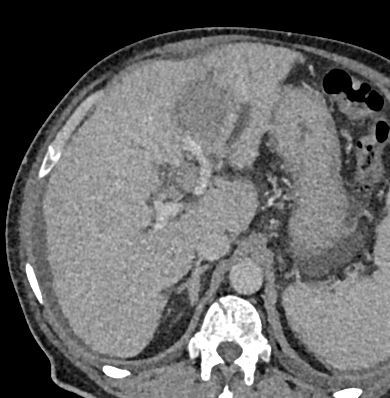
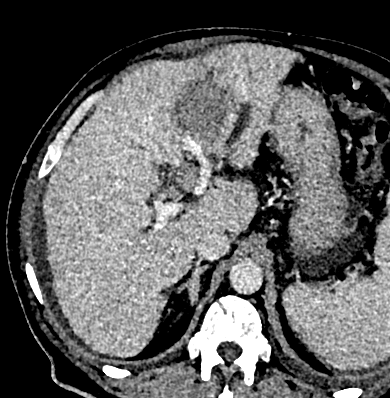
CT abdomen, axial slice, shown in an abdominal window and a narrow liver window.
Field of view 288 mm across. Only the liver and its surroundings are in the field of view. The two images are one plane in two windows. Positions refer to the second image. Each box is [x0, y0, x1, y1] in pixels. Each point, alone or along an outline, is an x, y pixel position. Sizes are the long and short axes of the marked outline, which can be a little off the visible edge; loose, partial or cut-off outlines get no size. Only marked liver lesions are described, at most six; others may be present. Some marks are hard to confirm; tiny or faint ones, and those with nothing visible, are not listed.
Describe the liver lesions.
This slice shows a large hypoattenuating lesion in the left hepatic lobe.
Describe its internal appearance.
Its attenuation is about 60 HU; the adjacent liver is about 85 HU.
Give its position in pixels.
Location on the image: (205, 108).